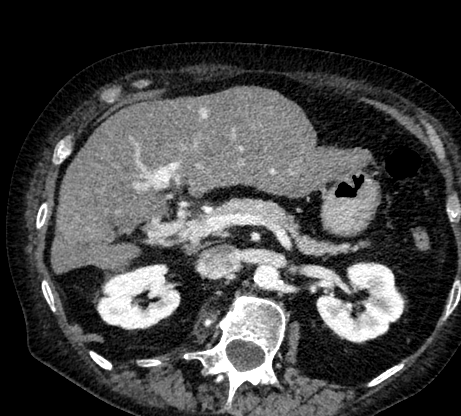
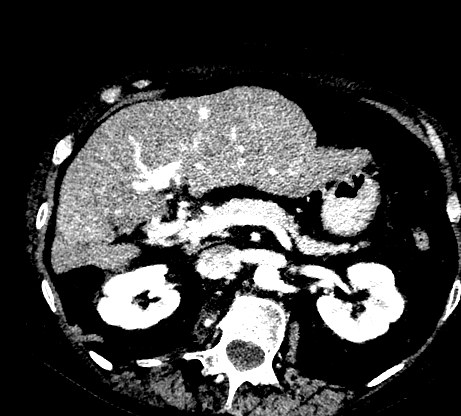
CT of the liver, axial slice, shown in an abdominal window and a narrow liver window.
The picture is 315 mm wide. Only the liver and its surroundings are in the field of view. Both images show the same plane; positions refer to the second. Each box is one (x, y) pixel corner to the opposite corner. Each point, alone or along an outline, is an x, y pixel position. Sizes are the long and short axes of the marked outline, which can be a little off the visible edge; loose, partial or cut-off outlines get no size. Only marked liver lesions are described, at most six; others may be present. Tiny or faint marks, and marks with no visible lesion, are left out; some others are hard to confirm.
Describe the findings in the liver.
There is a hyperattenuating focal lesion in the left hepatic lobe, measuring about 8 mm.
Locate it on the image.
It lies within (198, 107) to (208, 117).